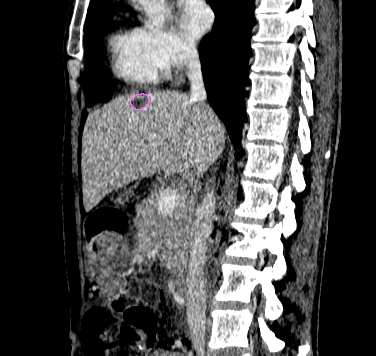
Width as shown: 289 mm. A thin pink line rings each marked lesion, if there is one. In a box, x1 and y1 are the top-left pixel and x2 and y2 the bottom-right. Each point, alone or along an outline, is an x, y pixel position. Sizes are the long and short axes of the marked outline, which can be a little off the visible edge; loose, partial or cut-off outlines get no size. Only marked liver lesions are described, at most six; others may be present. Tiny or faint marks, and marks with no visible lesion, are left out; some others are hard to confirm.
Portal venous abdominal CT, sagittal reformatted image, narrow liver window (level 90, width 200 HU).
{"findings": "A hypoattenuating, poorly enhancing focal lesion is seen in the left liver lobe; it measures about 14 by 11 mm on this plane.", "appearance": "It is hypoattenuating to the liver parenchyma by about 55 HU (50 versus 105 HU).", "impression": "Hypoattenuating, poorly enhancing focal lesion in the left liver lobe, 1.4 cm on this plane."}